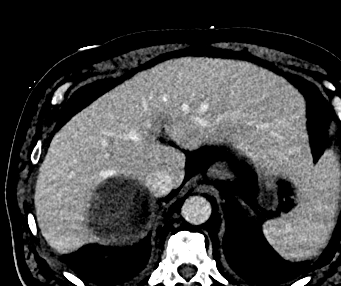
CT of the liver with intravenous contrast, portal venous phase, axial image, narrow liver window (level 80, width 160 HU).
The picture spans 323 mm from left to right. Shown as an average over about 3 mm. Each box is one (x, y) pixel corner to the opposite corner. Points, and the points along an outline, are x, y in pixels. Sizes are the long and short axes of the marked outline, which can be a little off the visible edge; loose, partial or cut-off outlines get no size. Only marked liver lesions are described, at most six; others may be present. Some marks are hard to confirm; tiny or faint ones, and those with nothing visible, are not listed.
{"findings": "This slice shows a hypoattenuating lesion mostly in the right hepatic lobe, about 7.0 x 6.5 cm.", "appearance": "It is hypoattenuating to the liver parenchyma by about 65 HU (30 versus 95 HU).", "position": "Its edge follows 117,176 136,179 149,190 154,199 153,212 150,226 148,230 138,239 127,243 116,243 102,240 97,237 86,226 85,222 86,211 89,205 90,197 93,190 107,178.", "impression": "Hypoattenuating lesion mostly in the right hepatic lobe, 7.0 cm on this slice."}